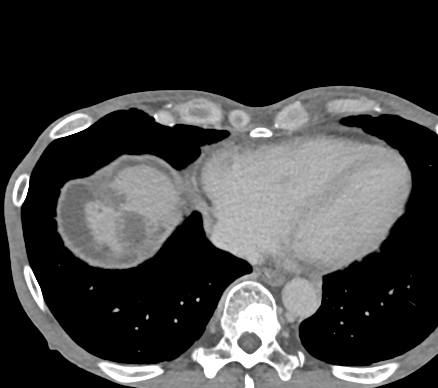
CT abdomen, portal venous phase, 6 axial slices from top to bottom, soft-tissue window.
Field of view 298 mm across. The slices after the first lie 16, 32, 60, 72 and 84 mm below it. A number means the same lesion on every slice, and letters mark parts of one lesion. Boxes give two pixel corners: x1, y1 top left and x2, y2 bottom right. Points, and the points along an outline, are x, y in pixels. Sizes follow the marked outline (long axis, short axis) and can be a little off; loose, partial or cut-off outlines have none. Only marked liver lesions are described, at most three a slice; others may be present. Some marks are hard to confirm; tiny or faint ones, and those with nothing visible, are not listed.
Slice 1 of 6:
(1) A poorly enhancing, hypoattenuating lesion is seen in the right liver lobe. It measures about 40 HU against about 95 HU in the liver around it. It could be a cluster of lesions or two adjacent lesions that have merged. Position: (133, 232).
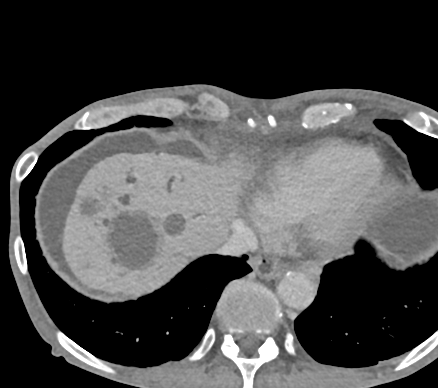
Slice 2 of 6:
This slice shows three marked areas that join into one lesion outside it. (1a) Rounded hypoattenuating part, 42 by 36 mm, in the right liver lobe, within x1=106 y1=211 x2=160 y2=270. (1b) Hypoattenuating, poorly enhancing part in the right hepatic lobe, at (90, 206). (1c) 16 by 14 mm rounded hypoattenuating part in the liver, within x1=162 y1=214 x2=184 y2=235. Part 1a is hypoattenuating to the liver parenchyma by about 65 HU (30 versus 95 HU).
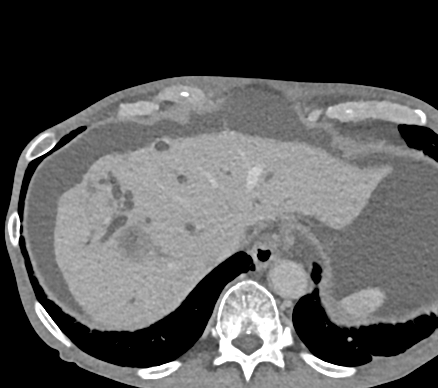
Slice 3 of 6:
Two marked liver lesions are seen on this slice. (1) Ovoid poorly enhancing, hypoattenuating mass, in the right lobe, at (134, 242). This slice passes near its lower end. (2) 6 mm hypoattenuating lesion in the right hepatic lobe, within x1=88 y1=184 x2=95 y2=192. Lesion 2 is too small to characterize. Lesion 1's attenuation is about 55 HU; the adjacent liver is about 95 HU.
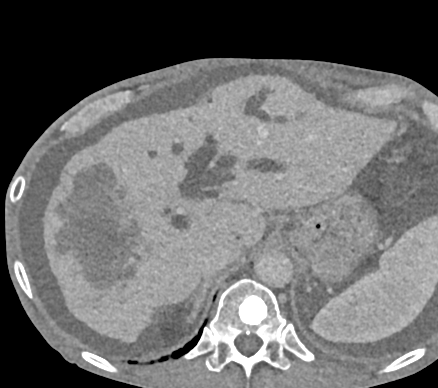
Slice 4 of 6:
(3) This slice shows a poorly enhancing, hypoattenuating lesion in the right lobe, about 86 by 62 mm. It is hypoattenuating to the liver parenchyma by about 50 HU (45 versus 95 HU). Location on the image: x1=53 y1=163 x2=147 y2=288.
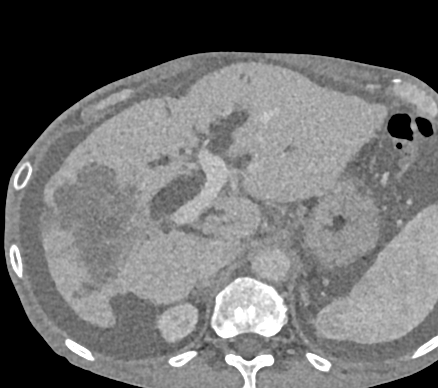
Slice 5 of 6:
(3) A large lobulated hypoattenuating, poorly enhancing lesion is seen in the right lobe. It measures about 50 HU against about 95 HU in the liver around it. It may consist of adjoining lesions. Position: (104, 221).
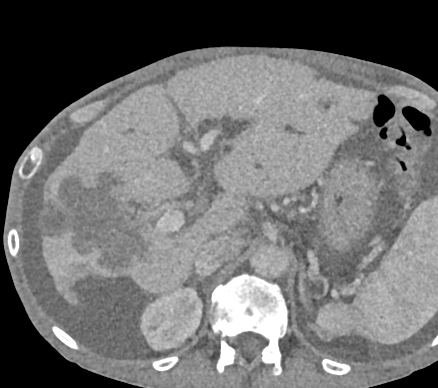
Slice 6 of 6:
(3) A hypoattenuating, poorly enhancing mass lesion is seen in the right lobe; it measures about 80 by 61 mm on this slice. It is hypoattenuating to the liver parenchyma by about 50 HU (45 versus 95 HU). Its bounding box is x1=38 y1=171 x2=149 y2=271.
Summary: Three marked liver lesions are seen on these slices in the right lobe.